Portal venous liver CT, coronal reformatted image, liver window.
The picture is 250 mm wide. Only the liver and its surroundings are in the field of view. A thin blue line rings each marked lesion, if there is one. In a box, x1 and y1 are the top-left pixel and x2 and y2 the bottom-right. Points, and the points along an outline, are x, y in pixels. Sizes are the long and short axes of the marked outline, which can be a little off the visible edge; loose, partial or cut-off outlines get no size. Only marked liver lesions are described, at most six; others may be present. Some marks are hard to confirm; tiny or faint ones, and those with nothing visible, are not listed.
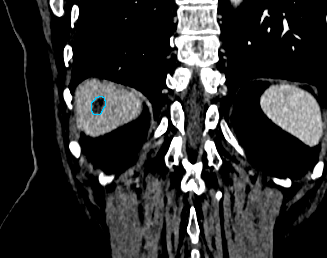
This plane shows a hypoattenuating focal lesion in the right hepatic lobe, about 14 by 9 mm. It measures about 10 HU against about 105 HU in the liver around it. Its margin is well defined.